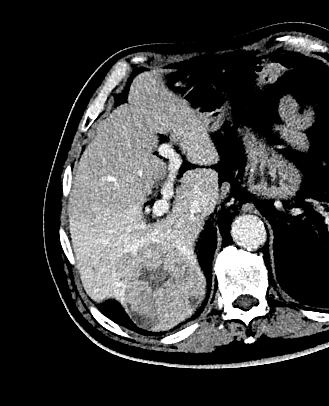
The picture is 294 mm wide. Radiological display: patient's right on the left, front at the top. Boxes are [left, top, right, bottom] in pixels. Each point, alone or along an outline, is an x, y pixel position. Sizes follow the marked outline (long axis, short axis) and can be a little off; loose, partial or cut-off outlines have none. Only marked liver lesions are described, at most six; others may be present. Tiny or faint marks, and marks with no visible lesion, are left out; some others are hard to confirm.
CT of the upper abdomen with intravenous contrast, portal venous phase, axial image, liver window, W 150 L 60.
{"findings": "There is a rounded hypoattenuating lesion in the right hepatic lobe, subcapsular, measuring about 8.2 x 7.8 cm.", "appearance": "It measures about 80 HU against about 100 HU in the liver around it.", "position": "It lies within [116, 243, 202, 330].", "impression": "Rounded hypoattenuating lesion in the right hepatic lobe, up to 8.2 cm here."}